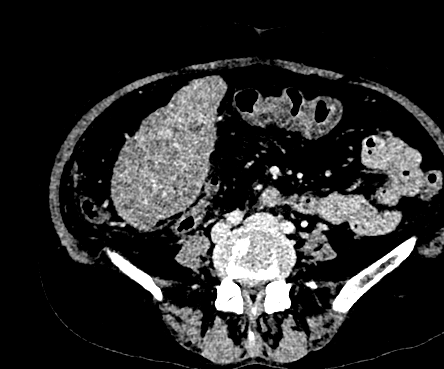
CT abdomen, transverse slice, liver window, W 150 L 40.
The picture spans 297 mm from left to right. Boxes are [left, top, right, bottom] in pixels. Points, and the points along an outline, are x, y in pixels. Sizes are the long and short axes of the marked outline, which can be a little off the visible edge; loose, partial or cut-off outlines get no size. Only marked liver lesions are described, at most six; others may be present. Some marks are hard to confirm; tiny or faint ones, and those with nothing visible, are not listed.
Findings: An ovoid hypoattenuating lesion is seen in the liver; it measures about 1.1 x 0.7 cm on this slice. Its attenuation is about 25 HU; the adjacent liver is about 55 HU. Its edge follows 192,124 202,126 202,132 198,134 190,132 187,127.
Impression: Ovoid hypoattenuating lesion, 1.1 cm, in the liver.